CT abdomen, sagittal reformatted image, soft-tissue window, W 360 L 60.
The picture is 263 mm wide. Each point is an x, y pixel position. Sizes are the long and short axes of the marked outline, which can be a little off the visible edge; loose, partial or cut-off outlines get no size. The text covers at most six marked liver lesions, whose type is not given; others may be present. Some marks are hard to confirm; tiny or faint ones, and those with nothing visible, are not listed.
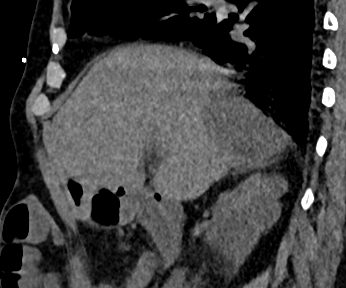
There is an oval focal lesion mainly in the right lobe, subcapsular, measuring about 61 x 39 mm.